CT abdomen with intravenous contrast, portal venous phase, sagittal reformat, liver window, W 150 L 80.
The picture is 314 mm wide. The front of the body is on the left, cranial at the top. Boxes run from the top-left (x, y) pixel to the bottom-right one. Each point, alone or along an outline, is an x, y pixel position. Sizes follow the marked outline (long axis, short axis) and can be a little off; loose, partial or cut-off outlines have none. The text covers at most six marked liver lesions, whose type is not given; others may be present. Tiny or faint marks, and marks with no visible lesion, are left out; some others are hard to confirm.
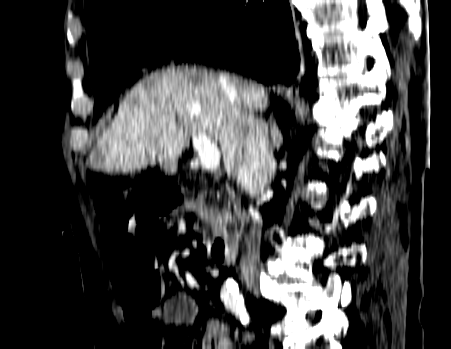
- Findings: Two marked liver lesions are seen on this plane. (1) Hypoattenuating lesion, in the left lobe, at (149, 85). (2) 10 by 7 mm hypoattenuating lesion in the left hepatic lobe, outline 193,72 201,72 201,82 199,82 198,85 194,85 192,82.
- Appearance: Lesion 1's attenuation is about 85 HU; the adjacent liver is about 105 HU.
- Impression: Two liver lesions in the left lobe on this plane.